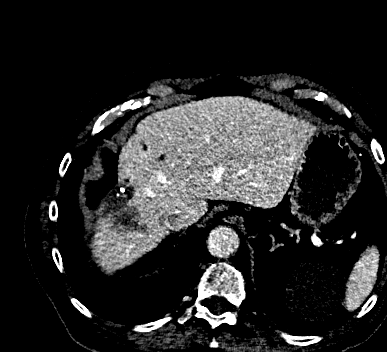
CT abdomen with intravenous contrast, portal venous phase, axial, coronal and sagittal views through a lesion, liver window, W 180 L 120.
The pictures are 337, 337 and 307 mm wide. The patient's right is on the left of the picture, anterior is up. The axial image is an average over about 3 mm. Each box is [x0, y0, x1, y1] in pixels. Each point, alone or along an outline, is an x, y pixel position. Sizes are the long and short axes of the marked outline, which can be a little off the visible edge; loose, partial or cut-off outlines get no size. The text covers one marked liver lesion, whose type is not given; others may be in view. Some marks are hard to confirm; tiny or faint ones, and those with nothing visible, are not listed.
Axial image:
Hypoattenuating lesion in the liver. Its attenuation is about 75 HU; the adjacent liver is about 135 HU. Location on the image: (129, 218).
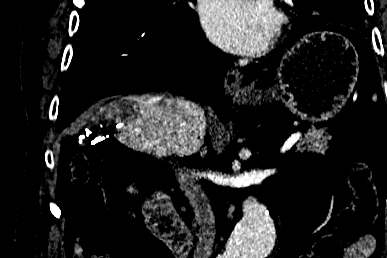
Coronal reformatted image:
Position: (128, 109).
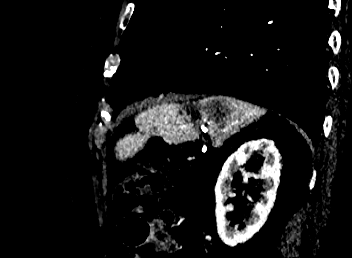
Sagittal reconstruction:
25 by 22 mm. Its bounding box is [203, 99, 231, 124].
Conclusion: Hypoattenuating lesion in the liver.